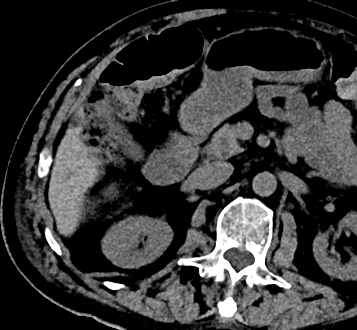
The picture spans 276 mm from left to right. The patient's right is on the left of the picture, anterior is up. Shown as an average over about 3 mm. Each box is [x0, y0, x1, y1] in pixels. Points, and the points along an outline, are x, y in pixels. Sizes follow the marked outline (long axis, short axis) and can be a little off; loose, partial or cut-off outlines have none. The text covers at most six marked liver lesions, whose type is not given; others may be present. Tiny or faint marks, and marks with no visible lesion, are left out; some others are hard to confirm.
CT of the liver, transverse slice, liver window.
Findings: A hypoattenuating focal lesion is seen in the right lobe; it measures about 0.8 cm on this slice. Its bounding box is [71, 118, 79, 126].
Impression: Hypoattenuating focal lesion, 8 mm, in the right lobe.